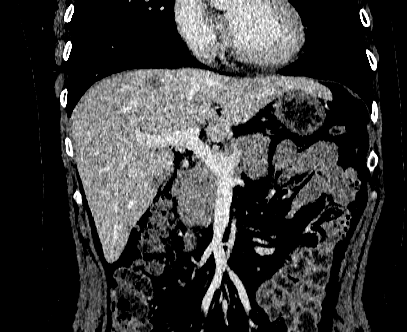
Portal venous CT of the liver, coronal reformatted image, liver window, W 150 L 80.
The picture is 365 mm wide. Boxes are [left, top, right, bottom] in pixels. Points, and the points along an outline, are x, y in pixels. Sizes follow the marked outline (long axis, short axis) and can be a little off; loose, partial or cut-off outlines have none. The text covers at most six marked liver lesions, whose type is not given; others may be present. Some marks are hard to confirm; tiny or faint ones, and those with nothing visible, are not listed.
Description: Three focal liver lesions are marked on this plane. (1) 1.3 x 1.1 cm rounded hypoattenuating lesion in the liver, within [148, 74, 159, 87]. (2) 0.6 x 0.4 cm hypoattenuating lesion in the liver, within [154, 179, 158, 184]. (3) Hypoattenuating lesion, in the right liver lobe, at (128, 227). Lesion 1 measures about 70 HU against about 95 HU in the liver around it.
Conclusion: Three liver lesions, the largest 1.3 cm on this plane. All are hypoattenuating to the liver.